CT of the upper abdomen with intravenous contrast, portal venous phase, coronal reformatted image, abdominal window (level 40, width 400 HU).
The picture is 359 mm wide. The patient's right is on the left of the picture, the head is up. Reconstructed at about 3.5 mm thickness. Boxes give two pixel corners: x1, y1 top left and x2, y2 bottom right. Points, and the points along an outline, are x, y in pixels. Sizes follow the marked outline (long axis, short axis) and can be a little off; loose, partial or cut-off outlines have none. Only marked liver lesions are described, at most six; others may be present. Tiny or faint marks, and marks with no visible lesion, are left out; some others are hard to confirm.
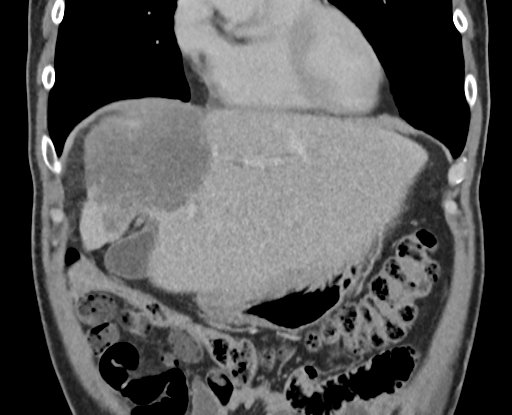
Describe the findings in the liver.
This plane shows a hypoattenuating, poorly enhancing lesion mainly in the right lobe, subcapsular, about 106 x 82 mm.
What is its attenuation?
Its attenuation is about 45 HU; the adjacent liver is about 95 HU.
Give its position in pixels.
Position: x1=86 y1=97 x2=210 y2=233.